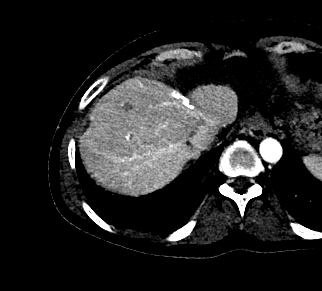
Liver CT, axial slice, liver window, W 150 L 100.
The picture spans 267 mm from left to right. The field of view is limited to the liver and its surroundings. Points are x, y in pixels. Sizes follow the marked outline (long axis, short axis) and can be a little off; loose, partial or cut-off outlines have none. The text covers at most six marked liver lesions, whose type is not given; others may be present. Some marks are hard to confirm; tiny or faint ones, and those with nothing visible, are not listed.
- Findings: This slice shows a hypoattenuating lesion in the right hepatic lobe, toward the front. This slice passes near its lower end.
- Position: (126, 106).
- Impression: Hypoattenuating lesion in the right hepatic lobe.